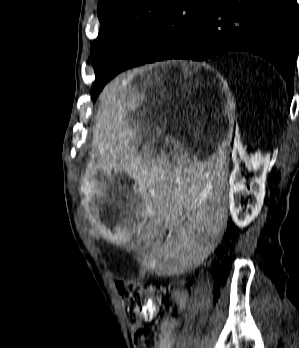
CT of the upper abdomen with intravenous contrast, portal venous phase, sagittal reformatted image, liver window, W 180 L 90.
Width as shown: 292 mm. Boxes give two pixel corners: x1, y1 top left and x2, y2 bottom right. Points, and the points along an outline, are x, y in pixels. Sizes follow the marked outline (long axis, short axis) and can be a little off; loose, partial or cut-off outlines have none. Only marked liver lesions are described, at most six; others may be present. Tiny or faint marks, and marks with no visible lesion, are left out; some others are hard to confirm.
FINDINGS: This plane shows three marked liver lesions. (1) Round hypoattenuating lesion, 11.8 x 11.1 cm, mainly in the right lobe, subcapsular, within x1=115 y1=59 x2=232 y2=169. (2) 7.0 x 5.1 cm poorly enhancing, hypoattenuating lesion mostly in the right hepatic lobe, within x1=91 y1=168 x2=142 y2=232. (3) Faintly hypoattenuating lesion in the right hepatic lobe, at (206, 239). Lesion 1 measures about 40 HU against about 100 HU in the liver around it. It enhances only in part, measuring from about 15 to 85 HU.
Summary: Multiple liver lesions in the right lobe, up to 11.8 cm here. All are hypoattenuating to the liver.